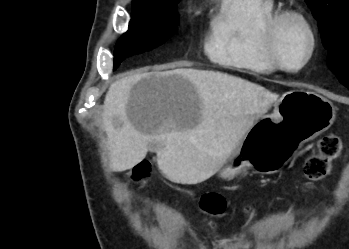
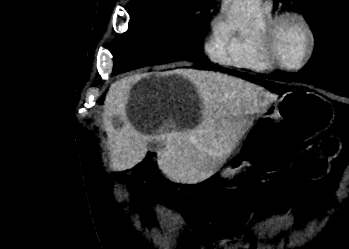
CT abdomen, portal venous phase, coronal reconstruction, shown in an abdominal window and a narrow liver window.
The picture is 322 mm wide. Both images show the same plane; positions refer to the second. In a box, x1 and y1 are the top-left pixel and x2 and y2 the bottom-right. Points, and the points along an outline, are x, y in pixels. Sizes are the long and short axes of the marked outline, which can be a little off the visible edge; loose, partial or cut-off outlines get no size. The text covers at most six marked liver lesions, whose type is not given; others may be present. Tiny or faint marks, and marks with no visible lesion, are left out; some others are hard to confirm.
Description: This plane shows at least two marked areas that join into one lesion outside it. (1a) Poorly enhancing, hypoattenuating part, 7.4 x 7.1 cm, in the liver, within x1=126 y1=73 x2=202 y2=149. (1b) Rounded hypoattenuating part, 1.3 x 1.1 cm, in the right hepatic lobe, within x1=111 y1=116 x2=123 y2=128. Part 1a's attenuation is about 45 HU; the adjacent liver is about 110 HU.